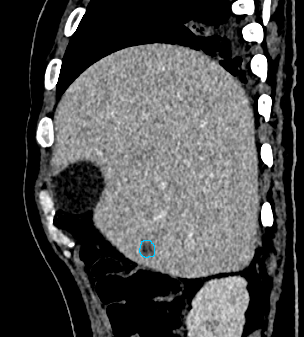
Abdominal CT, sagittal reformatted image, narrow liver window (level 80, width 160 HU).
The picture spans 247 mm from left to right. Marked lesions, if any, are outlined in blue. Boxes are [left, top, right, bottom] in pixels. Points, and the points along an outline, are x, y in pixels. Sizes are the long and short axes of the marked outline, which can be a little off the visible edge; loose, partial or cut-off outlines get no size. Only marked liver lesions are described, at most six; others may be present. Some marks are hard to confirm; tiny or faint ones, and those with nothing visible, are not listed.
- Findings: A round hypoattenuating lesion is seen in the right hepatic lobe; it measures about 1.4 x 1.2 cm on this plane.
- Appearance: Its attenuation is about 45 HU; the adjacent liver is about 90 HU.
- Impression: Round hypoattenuating lesion, 1.4 cm, in the right hepatic lobe.